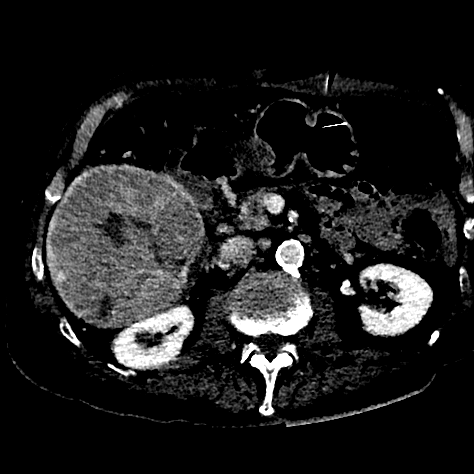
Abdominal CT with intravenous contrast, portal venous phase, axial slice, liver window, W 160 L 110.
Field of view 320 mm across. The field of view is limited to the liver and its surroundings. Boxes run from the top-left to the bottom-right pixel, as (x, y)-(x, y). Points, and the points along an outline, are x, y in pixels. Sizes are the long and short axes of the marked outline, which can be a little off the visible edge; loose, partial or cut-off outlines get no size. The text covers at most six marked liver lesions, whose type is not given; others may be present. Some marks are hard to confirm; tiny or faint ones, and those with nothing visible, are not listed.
Description: A round lesion is seen mostly in the right hepatic lobe, subcapsular; it measures about 114 x 104 mm on this slice. It lies within (51, 165)-(203, 331).
Conclusion: Round lesion mostly in the right hepatic lobe, up to 11.4 cm here.